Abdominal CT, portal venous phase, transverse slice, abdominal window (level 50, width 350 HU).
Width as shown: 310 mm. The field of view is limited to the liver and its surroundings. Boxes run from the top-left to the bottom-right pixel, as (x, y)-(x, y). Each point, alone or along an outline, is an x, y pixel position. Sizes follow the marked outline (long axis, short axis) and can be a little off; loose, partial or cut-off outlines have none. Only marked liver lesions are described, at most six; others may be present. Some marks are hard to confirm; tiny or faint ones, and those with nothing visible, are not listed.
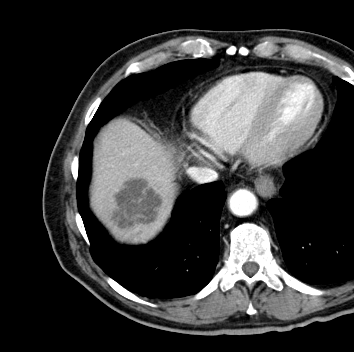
On this image: Round hypoattenuating mass in the right lobe, about 48 x 42 mm. It is hypoattenuating to the liver parenchyma by about 80 HU (30 versus 110 HU). Its margin is well defined. Position: (111, 178)-(161, 228).
Conclusion: Round hypoattenuating mass in the right lobe, 4.8 cm on this slice.